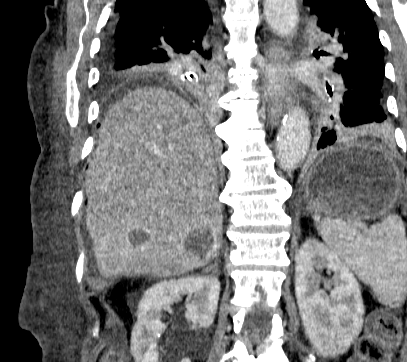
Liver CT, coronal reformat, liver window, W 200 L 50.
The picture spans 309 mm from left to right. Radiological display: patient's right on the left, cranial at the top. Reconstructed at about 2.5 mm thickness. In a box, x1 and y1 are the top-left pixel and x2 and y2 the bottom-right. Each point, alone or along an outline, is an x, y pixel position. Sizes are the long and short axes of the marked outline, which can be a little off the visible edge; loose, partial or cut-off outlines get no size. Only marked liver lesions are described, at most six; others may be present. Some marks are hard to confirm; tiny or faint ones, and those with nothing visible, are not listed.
- Findings: Two focal liver lesions are marked on this plane. (1) Rounded hypoattenuating focal lesion, 24 x 23 mm, mainly in the right lobe, outline 201,228 207,228 210,230 213,242 211,252 206,257 198,258 187,252 185,249 185,240 188,233 192,232 195,229. (2) Round hypoattenuating lesion, 15 x 13 mm, in the right liver lobe, outline 135,229 142,230 147,234 147,240 143,244 133,245 130,241 129,234 132,230.
- Appearance: Lesion 1's attenuation is about 35 HU; the adjacent liver is about 70 HU.
- Impression: Two liver lesions in the right lobe, the largest 2.4 cm on this plane.